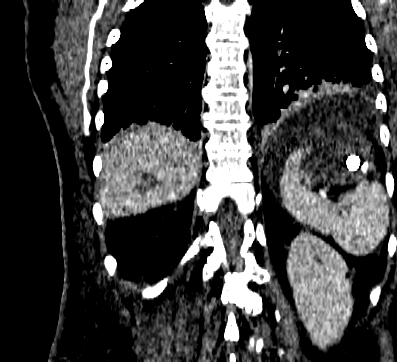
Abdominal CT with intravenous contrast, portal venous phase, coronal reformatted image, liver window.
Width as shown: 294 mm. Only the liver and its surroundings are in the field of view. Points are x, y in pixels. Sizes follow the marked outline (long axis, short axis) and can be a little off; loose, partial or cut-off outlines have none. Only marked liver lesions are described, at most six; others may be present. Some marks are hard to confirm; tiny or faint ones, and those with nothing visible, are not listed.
FINDINGS: There is a poorly enhancing, hypoattenuating lesion in the right lobe, measuring about 1.8 x 1.4 cm. It is hypoattenuating to the liver parenchyma by about 50 HU (50 versus 100 HU).
Conclusion: Poorly enhancing, hypoattenuating lesion in the right lobe, up to 1.8 cm here.